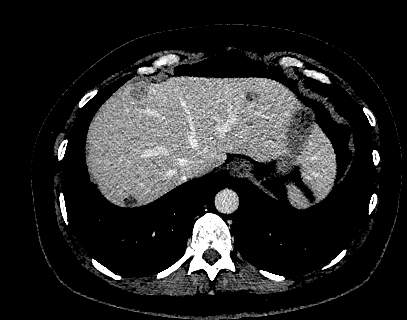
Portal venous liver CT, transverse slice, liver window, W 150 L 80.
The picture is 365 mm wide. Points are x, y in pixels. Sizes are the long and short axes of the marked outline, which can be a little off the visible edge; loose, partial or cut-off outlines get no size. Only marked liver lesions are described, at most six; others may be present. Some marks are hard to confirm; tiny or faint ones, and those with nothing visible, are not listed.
Description: This slice shows three marked liver lesions. (1) 14 x 13 mm round slightly hypoattenuating lesion in the liver, at (138, 92). (2) Hypoattenuating focal lesion, 12 x 9 mm, in the left liver lobe, at (251, 96). (3) 10 x 9 mm rounded hypoattenuating lesion in the right lobe, toward the back, subcapsular, at (130, 201). Lesion 1 measures about 75 HU against about 90 HU in the liver around it.
IMPRESSION: Multiple liver lesions in both lobes, up to 1.4 cm here. All are hypoattenuating to the liver.